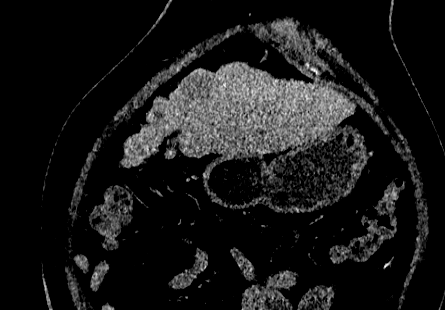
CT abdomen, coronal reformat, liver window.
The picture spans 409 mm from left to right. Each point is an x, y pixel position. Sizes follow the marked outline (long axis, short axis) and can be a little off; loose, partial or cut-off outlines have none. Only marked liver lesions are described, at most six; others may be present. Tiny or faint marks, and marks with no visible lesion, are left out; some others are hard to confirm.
There is a lesion in the liver, measuring about 35 x 27 mm. Position: (194, 92).